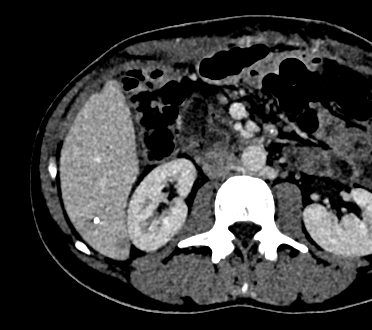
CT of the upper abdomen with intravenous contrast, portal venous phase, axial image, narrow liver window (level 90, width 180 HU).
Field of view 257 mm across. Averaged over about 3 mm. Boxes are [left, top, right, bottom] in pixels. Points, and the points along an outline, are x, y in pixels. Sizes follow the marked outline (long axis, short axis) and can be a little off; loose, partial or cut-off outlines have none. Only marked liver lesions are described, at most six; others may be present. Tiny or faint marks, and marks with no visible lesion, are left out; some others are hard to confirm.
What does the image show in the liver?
This slice shows a rounded hypoattenuating lesion in the right liver lobe, posteriorly, about 1.0 x 0.8 cm.
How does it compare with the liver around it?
It is hypoattenuating to the liver parenchyma by about 30 HU (80 versus 110 HU).
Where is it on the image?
Location on the image: [116, 238, 128, 250].